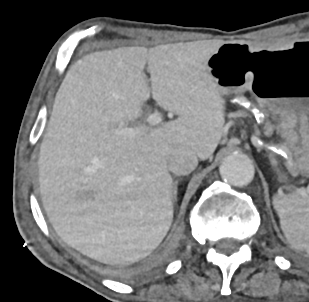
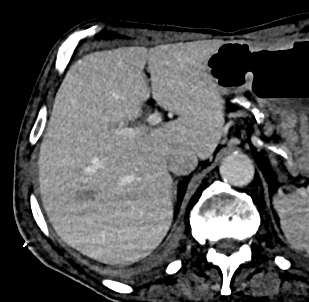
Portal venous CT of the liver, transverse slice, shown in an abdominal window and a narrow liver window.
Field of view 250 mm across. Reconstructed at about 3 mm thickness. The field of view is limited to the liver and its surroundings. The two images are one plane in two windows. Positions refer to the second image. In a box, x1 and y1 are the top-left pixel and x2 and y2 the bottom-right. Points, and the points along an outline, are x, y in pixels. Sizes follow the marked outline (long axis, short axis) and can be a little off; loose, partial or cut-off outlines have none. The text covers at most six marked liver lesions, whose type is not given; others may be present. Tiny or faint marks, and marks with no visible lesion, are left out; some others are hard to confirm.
There is an ovoid hypoattenuating lesion in the right hepatic lobe. This slice passes near its lower end. Its attenuation is about 75 HU; the adjacent liver is about 105 HU. Position: (86, 195).